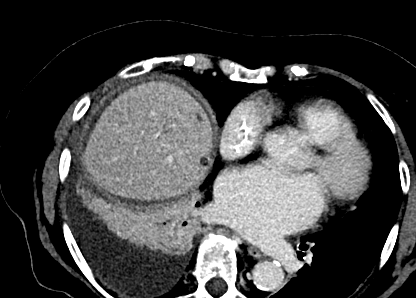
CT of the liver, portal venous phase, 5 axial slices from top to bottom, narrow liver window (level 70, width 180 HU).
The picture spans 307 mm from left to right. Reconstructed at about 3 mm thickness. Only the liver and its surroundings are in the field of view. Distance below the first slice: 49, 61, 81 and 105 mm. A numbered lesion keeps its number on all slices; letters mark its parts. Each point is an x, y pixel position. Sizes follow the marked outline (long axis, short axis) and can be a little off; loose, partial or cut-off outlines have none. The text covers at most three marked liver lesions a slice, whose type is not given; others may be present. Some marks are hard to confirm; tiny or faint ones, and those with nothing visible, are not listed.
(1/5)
(1) Hypoattenuating lesion in the liver, about 0.7 cm. At this size it is too small to characterize. It lies at (204, 161).
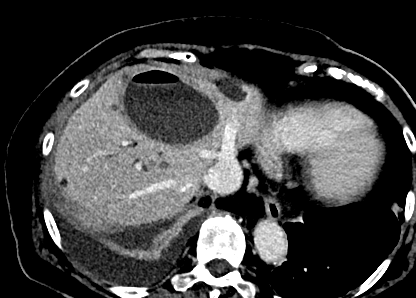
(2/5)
At least three marked liver lesions are seen on this slice. (2) 7.1 x 5.0 cm hypoattenuating lesion in the liver, at (178, 113). (3) 2.0 x 1.4 cm hypoattenuating lesion in the left hepatic lobe, at (232, 89). (4) 0.6 cm hypoattenuating lesion in the right liver lobe, at (63, 182). At this size, lesion 4 is too small to characterize. Lesion 2 is hypoattenuating to the liver parenchyma by about 65 HU (20 versus 85 HU). Its attenuation is heterogeneous.
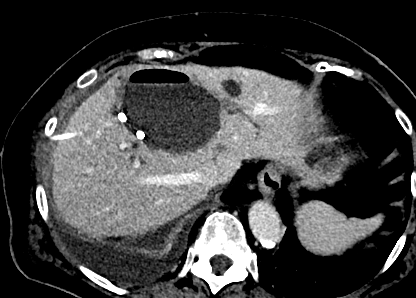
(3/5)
This slice shows at least two marked liver lesions. (2) Oval hypoattenuating lesion, 7.8 x 5.7 cm, in the liver, at (160, 106). (3) 1.5 x 1.2 cm hypoattenuating lesion in the left lobe, at (232, 88). Lesion 2 measures about 20 HU against about 85 HU in the liver around it. Its attenuation is heterogeneous.
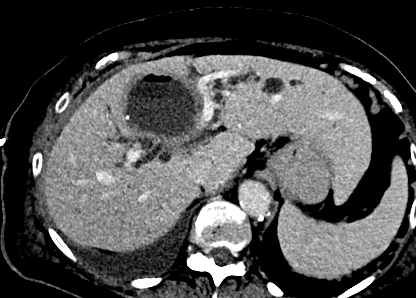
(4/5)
This slice shows three marked liver lesions. (2) Round hypoattenuating lesion, 5.6 x 4.7 cm, in the liver, at (161, 104). (5) 1.6 x 1.2 cm hypoattenuating lesion in the left lobe, at (273, 85). (6) 1.0 x 1.0 cm hypoattenuating lesion in the liver, at (164, 155). Lesion 2 measures about 15 HU against about 80 HU in the liver around it.
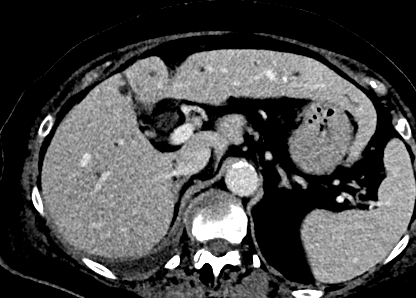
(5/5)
(7) Hypoattenuating lesion in the liver, about 0.8 cm. Position: (124, 90).
Summary: These slices show seven marked liver lesions in both lobes. The largest has a longest axial diameter of 84 mm over all slices, spans 68 mm from top to bottom and holds about 140 mL.